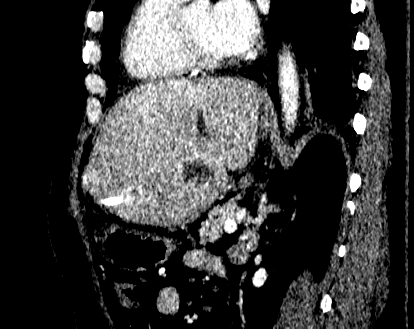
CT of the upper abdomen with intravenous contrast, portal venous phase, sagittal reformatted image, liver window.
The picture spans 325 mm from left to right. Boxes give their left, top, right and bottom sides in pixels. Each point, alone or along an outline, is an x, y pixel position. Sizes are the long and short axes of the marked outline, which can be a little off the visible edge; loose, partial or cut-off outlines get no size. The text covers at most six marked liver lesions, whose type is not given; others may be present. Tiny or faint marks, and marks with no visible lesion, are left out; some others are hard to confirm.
Description: This plane shows a hypoattenuating, poorly enhancing lesion in the left liver lobe, about 2.6 x 2.0 cm. It measures about 45 HU against about 95 HU in the liver around it. Its outline runs through (193, 159) (200, 159) (207, 164) (213, 173) (213, 177) (211, 180) (205, 181) (202, 184) (194, 184) (193, 182) (188, 182) (184, 180) (183, 164) (188, 160).
IMPRESSION: Hypoattenuating, poorly enhancing lesion in the left liver lobe, up to 2.6 cm here.